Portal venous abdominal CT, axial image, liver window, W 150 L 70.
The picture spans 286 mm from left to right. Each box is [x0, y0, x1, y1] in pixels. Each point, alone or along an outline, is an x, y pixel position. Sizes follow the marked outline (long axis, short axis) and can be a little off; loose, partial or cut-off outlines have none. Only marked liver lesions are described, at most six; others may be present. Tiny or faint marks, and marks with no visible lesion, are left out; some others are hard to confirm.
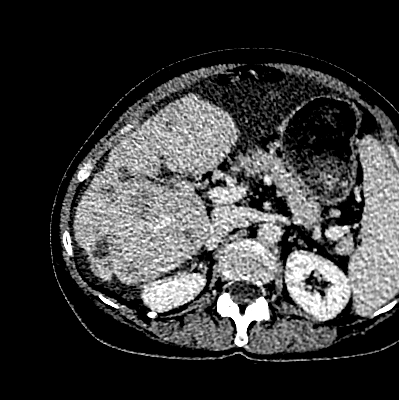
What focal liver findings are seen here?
There are four marked areas on this slice; they are parts of three liver lesions. (1a) Faintly hypoattenuating part in the right hepatic lobe, at (140, 202). This slice passes near its lower end. (2) Hypoattenuating, poorly enhancing lesion, in the right liver lobe, at (101, 251). (1b) Poorly enhancing, hypoattenuating part, in the right liver lobe, at (109, 192). It is larger on the slices above. (3) Hypoattenuating lesion in the right lobe, at (125, 177).
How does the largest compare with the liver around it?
Part 1a's attenuation is about 75 HU; the adjacent liver is about 90 HU.